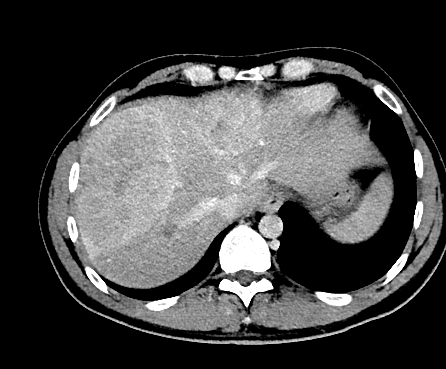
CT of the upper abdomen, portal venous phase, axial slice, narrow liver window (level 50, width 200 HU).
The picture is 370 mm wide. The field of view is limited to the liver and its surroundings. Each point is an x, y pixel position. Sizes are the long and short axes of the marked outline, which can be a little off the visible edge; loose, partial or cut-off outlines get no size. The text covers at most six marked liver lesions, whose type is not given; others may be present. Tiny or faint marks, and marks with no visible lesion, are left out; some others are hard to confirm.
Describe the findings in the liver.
At least two marked liver lesions are seen on this slice. (1) 112 x 70 mm almost isoattenuating lesion mainly in the right lobe, at (127, 165). (2) Round hypoattenuating lesion, 13 x 11 mm, in the right hepatic lobe, at (168, 230).